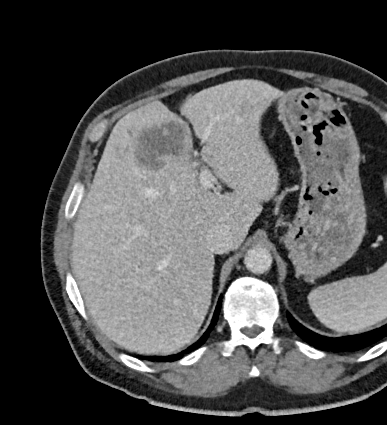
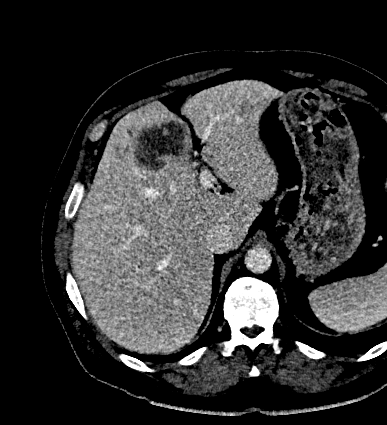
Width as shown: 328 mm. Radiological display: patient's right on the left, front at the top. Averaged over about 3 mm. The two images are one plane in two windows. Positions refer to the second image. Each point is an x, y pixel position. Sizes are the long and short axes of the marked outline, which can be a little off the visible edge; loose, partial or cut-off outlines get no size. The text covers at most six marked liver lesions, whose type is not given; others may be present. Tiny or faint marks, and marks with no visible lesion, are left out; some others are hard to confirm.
CT abdomen, portal venous phase, axial image, shown in an abdominal window and a narrow liver window.
FINDINGS: There is a hypoattenuating mass lesion in the liver, measuring about 5.1 x 3.7 cm. It measures about 40 HU against about 110 HU in the liver around it. It is partially enhancing, ranging from about 20 to 80 HU.
Impression: Hypoattenuating mass lesion in the liver, 5.1 cm on this slice.